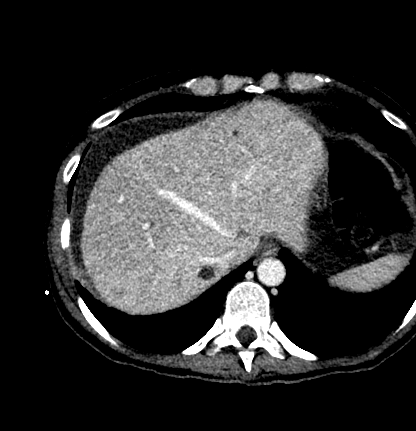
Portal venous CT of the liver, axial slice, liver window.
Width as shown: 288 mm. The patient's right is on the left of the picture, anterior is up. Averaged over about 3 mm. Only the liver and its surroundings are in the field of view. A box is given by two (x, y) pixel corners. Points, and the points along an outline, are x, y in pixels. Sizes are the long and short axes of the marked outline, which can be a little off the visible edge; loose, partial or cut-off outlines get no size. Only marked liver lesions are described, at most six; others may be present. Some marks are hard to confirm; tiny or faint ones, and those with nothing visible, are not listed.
- Findings: Two focal liver lesions are marked on this slice. (1) 12 by 10 mm round hypoattenuating lesion in the liver, outline (206, 265) (213, 267) (214, 270) (213, 276) (209, 279) (203, 279) (198, 275) (201, 268). (2) Hypoattenuating lesion, 4 mm, in the left liver lobe, within (233, 130)-(238, 135). At this size, lesion 2 is too small to characterize.
- Appearance: Lesion 1's attenuation is about 40 HU; the adjacent liver is about 135 HU. It is well circumscribed.
- Impression: Two liver lesions, the largest 1.2 cm on this slice.